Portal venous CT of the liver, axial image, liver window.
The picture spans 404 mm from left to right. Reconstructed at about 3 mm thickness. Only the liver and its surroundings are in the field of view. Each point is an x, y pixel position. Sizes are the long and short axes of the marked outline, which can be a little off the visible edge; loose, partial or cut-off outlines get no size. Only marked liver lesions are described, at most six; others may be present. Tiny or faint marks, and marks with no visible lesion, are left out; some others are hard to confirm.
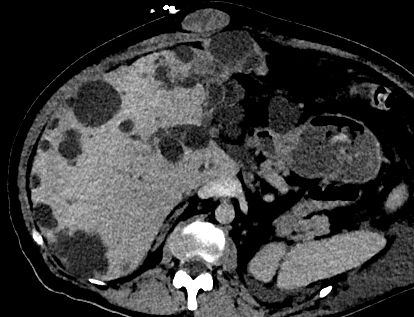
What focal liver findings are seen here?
This slice shows at least 13 marked areas, which belong to at least three liver lesions. (1a) Large hypoattenuating part, in the left lobe, subcapsular, at (203, 75). (1b) Hypoattenuating part, 6.4 x 4.5 cm, in the right hepatic lobe, at (83, 252). (1c) Hypoattenuating part, 5.5 x 4.4 cm, mainly in the right lobe, at (95, 102). (1d) Hypoattenuating part, 5.4 x 3.2 cm, mainly in the left lobe, at (170, 147). (1e) Ovoid hypoattenuating part, 4.3 x 3.2 cm, in the left liver lobe, at (284, 118). (1f) 3.1 x 2.3 cm ovoid hypoattenuating part in the right lobe, at (70, 148).
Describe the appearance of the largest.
Part 1a's attenuation is about 20 HU; the adjacent liver is about 70 HU. It is heterogeneous, ranging from about 0 to 55 HU. Its outline is notched, as when neighboring lesions touch.